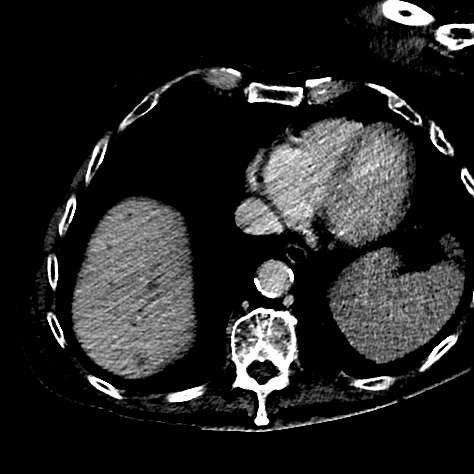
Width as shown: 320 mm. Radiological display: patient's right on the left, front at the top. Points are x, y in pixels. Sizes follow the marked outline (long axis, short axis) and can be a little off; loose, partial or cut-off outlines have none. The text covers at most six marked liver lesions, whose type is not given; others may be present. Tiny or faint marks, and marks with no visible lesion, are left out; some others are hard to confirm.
CT of the liver with intravenous contrast, portal venous phase, transverse slice, narrow liver window (level 110, width 160 HU).
On this image: This slice shows at least two marked liver lesions. (1) Faintly hypoattenuating focal lesion in the right liver lobe, posteriorly, at (144, 355). (2) 5 mm hypoattenuating focal lesion in the right liver lobe, at (151, 286). Lesion 2 is too small to characterize.
Impression: Multiple liver lesions in the right lobe.